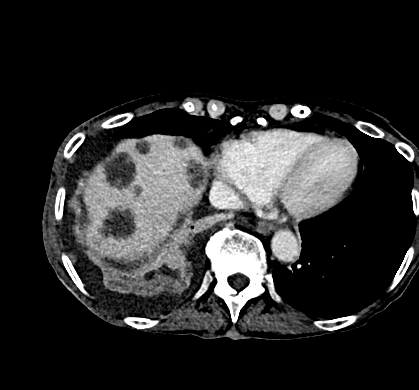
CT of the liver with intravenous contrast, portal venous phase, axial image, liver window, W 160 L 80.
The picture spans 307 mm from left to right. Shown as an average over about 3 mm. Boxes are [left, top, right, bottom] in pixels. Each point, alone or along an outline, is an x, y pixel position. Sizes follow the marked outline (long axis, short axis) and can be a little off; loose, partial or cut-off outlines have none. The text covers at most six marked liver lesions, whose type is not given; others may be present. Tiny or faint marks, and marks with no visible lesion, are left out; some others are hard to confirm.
{"findings": "There are six marked areas on this slice; they are parts of four liver lesions. (1a) Hypoattenuating, poorly enhancing part in the right lobe, at (119, 169). It is larger on the slices below. (1b) Rounded poorly enhancing, hypoattenuating part in the right lobe, at (119, 223). It is larger on the slices below. (2) Hypoattenuating, poorly enhancing lesion, in the liver, at (197, 173). It is larger on the slices below. (3) 11 by 10 mm rounded poorly enhancing, hypoattenuating focal lesion in the right hepatic lobe, anteriorly, outline 142,140 146,141 149,145 149,150 143,154 138,152 135,147 136,143. (4) Hypoattenuating, poorly enhancing lesion, 11 by 8 mm, in the liver, abutting the liver capsule, outline 179,137 183,138 187,142 187,145 184,148 179,148 174,145 174,140. (1c) Hypoattenuating part in the right liver lobe, at (137, 190). This slice passes near its upper end.", "appearance": "Part 1a's attenuation is about 35 HU; the adjacent liver is about 105 HU.", "impression": "Multiple liver lesions. All are hypoattenuating to the liver."}